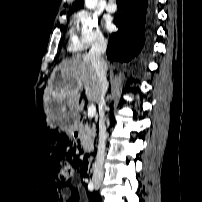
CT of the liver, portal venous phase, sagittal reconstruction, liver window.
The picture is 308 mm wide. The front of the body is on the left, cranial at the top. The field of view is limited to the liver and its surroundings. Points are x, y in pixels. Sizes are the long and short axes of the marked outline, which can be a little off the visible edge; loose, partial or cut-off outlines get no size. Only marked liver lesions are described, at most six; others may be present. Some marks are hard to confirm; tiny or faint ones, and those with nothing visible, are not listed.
FINDINGS: A lobulated hypoattenuating lesion is seen in the left liver lobe; it measures about 9.3 x 4.8 cm overall on this plane. It measures about 65 HU against about 85 HU in the liver around it. Its outline is notched, as when neighboring lesions touch.
Summary: Lobulated hypoattenuating lesion in the left liver lobe, up to 9.3 cm here.